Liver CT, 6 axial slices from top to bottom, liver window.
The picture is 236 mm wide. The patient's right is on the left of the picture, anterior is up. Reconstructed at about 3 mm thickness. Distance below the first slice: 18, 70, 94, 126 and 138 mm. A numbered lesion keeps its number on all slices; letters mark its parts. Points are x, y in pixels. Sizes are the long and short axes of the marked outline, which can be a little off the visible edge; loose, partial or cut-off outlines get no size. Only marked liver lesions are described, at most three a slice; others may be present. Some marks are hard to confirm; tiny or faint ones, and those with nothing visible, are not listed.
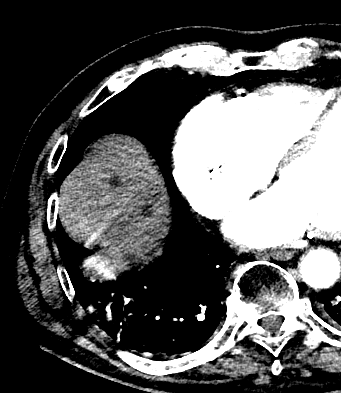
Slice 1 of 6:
(1) A hypoattenuating lesion is seen in the right liver lobe; it measures about 0.9 cm on this slice. At this size it is too small to characterize. It lies at (114, 181).
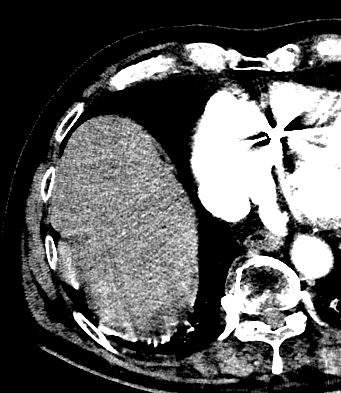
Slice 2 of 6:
(2) This slice shows a hypoattenuating focal lesion in the right lobe, toward the back. It is larger on the slices below. It measures about 20 HU against about 55 HU in the liver around it. Location on the image: (156, 322).
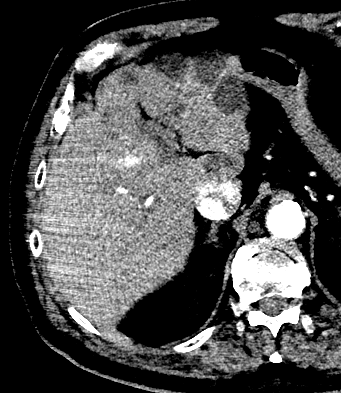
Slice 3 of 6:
There are five marked areas on this slice; they are parts of three liver lesions. (3a) Lobulated hypoattenuating part, 4.6 x 2.4 cm overall, mostly in the left hepatic lobe, subcapsular, at (230, 96). (3b) Hypoattenuating part, 2.2 x 1.7 cm, in the liver, at (172, 64). (4) 2.0 x 1.6 cm hypoattenuating focal lesion in the liver, at (216, 164). Part 3a's attenuation is about 10 HU; the adjacent liver is about 50 HU. It could be a cluster of lesions or two adjacent lesions that have merged.
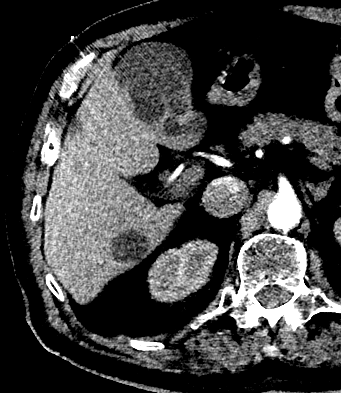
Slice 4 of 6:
This slice shows three marked liver lesions. (3) Lobulated hypoattenuating lesion in the liver, 7.8 x 5.8 cm overall, at (156, 75). (5) Hypoattenuating focal lesion in the right lobe, subcapsular, at (128, 246). This slice passes near its upper end. (6) 1.1 x 0.9 cm hypoattenuating lesion in the right hepatic lobe, toward the front, abutting the liver capsule, at (75, 126). Lesion 3's attenuation is about 10 HU; the adjacent liver is about 45 HU. Its outline is notched, as when neighboring lesions touch.
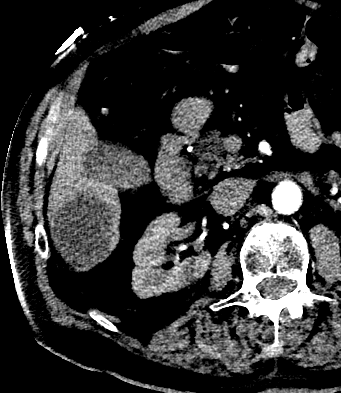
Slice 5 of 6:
(5) There is a round hypoattenuating lesion in the right hepatic lobe, subcapsular, measuring about 5.0 x 4.4 cm. It measures about 15 HU against about 50 HU in the liver around it.
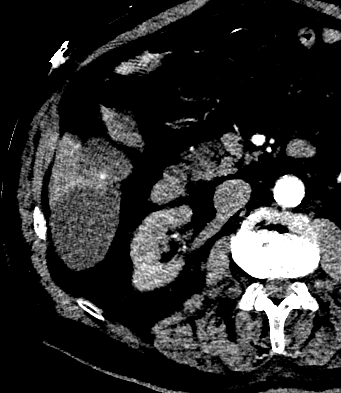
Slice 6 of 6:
(5) A hypoattenuating lesion is seen in the right hepatic lobe. It is hypoattenuating to the liver parenchyma by about 35 HU (10 versus 45 HU). It lies at (83, 234).
Impression: Seven marked liver lesions are seen on these slices in both lobes. The largest spans 102 mm transverse, 66 mm anteroposterior and 87 mm craniocaudal, volume about 110 mL.